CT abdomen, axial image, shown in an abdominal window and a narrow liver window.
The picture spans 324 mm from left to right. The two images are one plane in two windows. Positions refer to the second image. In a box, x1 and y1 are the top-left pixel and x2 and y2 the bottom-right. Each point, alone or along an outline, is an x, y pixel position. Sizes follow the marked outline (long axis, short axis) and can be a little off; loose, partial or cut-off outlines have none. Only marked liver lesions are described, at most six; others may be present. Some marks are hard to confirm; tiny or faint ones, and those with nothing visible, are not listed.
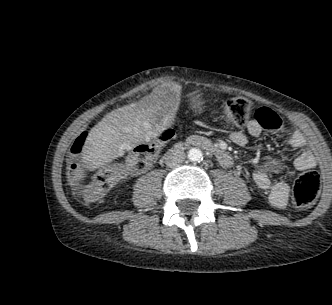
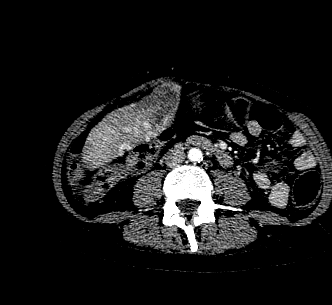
Description: This slice shows a hypoattenuating lesion in the liver, about 39 by 30 mm. Its attenuation is about 50 HU; the adjacent liver is about 75 HU. Position: x1=143 y1=86 x2=178 y2=123.
IMPRESSION: Hypoattenuating lesion, 3.9 cm, in the liver.